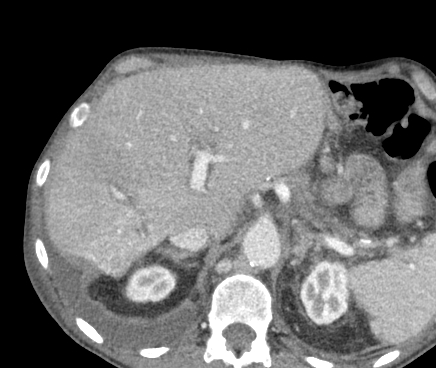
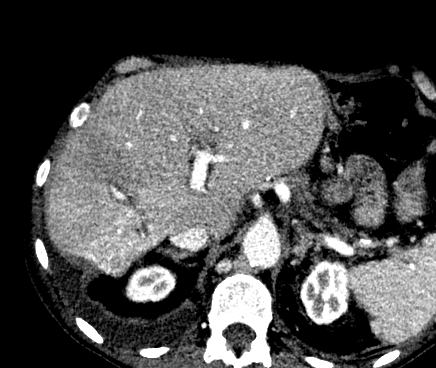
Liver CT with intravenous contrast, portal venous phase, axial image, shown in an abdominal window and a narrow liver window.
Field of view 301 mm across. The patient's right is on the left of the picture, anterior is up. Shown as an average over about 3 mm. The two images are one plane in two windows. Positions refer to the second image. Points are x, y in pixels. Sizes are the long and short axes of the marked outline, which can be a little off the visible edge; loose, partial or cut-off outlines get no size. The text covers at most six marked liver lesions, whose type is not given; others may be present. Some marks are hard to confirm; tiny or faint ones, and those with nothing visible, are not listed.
Findings: A faintly hypoattenuating mass lesion is seen in the right liver lobe. It measures about 90 HU against about 100 HU in the liver around it. It lies at (101, 160).
Impression: Faintly hypoattenuating mass lesion in the right liver lobe on this slice.